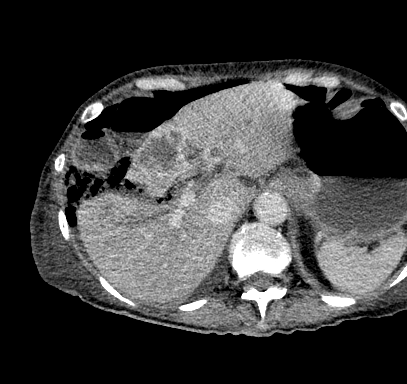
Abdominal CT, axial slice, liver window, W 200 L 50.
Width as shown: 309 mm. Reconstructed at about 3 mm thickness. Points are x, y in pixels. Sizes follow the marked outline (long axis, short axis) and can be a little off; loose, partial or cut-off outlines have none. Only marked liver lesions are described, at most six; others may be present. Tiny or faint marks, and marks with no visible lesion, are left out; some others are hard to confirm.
Findings: This slice shows at least two marked areas that join into one lesion outside it. (1a) Ovoid hypoattenuating part, 37 x 28 mm, mainly in the right lobe, at (162, 151). (1b) Hypoattenuating part, in the liver, at (192, 152). Part 1a measures about 40 HU against about 75 HU in the liver around it.